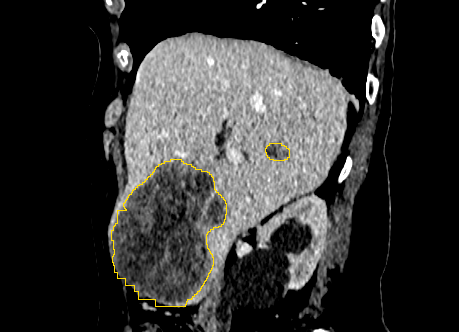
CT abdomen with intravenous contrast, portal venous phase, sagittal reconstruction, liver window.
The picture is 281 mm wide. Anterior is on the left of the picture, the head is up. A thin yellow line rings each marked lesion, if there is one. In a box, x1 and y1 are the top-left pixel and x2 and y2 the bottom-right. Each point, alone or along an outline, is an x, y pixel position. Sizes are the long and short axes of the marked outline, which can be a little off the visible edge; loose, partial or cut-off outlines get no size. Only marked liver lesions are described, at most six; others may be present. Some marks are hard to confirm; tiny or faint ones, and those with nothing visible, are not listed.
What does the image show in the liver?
This plane shows two marked liver lesions. (1) 9.0 x 6.2 cm hypoattenuating, poorly enhancing lesion mainly in the right lobe, subcapsular, at (160, 246). (2) Ovoid poorly enhancing, hypoattenuating lesion, 1.4 x 1.0 cm, in the right liver lobe, at (275, 151).
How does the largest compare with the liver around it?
Lesion 1 is hypoattenuating to the liver parenchyma by about 55 HU (45 versus 100 HU).